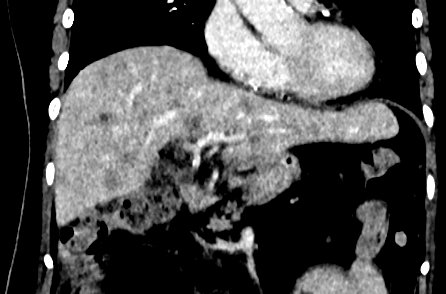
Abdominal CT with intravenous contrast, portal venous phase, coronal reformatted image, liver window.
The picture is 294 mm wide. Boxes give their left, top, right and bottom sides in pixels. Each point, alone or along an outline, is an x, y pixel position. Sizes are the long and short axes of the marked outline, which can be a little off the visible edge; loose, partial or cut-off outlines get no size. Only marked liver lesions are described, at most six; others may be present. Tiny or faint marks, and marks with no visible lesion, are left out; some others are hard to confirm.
Description: There are at least six marked areas on this plane; they are parts of at least five liver lesions. (1) Hypoattenuating mass lesion, in the liver, at (255, 136). (2a) Oval hypoattenuating part, 15 by 12 mm, in the right lobe, within left=104, top=168, right=121, bottom=190. (3) Round hypoattenuating, poorly enhancing lesion in the liver, at (192, 123). Only its margin lies in this plane. (2b) Hypoattenuating part, in the right lobe, at (127, 160). (4) Hypoattenuating focal lesion, 10 by 8 mm, in the liver, within left=240, top=98, right=252, bottom=111. (5) 9 mm hypoattenuating focal lesion in the right hepatic lobe, within left=97, top=112, right=110, bottom=123. Lesion 1 is hypoattenuating to the liver parenchyma by about 25 HU (70 versus 95 HU). It may consist of adjoining lesions.
Summary: Multiple liver lesions. All are hypoattenuating to the liver.